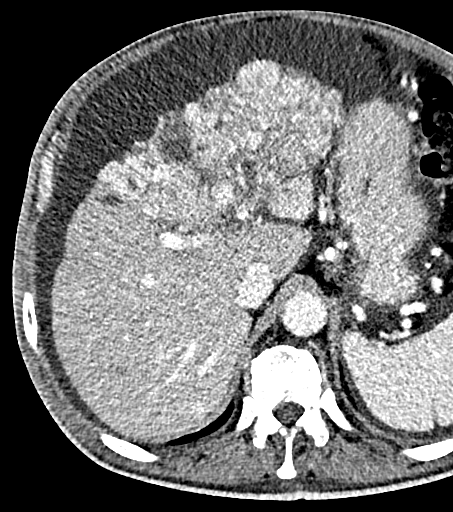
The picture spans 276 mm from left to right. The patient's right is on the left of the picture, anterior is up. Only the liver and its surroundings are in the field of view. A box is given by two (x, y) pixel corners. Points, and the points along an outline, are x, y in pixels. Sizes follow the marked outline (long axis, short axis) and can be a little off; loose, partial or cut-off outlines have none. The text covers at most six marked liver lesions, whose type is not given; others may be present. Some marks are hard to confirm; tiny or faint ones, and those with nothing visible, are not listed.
CT abdomen with intravenous contrast, portal venous phase, axial image, narrow liver window (level 50, width 150 HU).
{"findings": "This slice shows a large lesion with heterogeneous enhancement mainly in the left lobe.", "appearance": "It is partially enhancing, ranging from about 35 to 110 HU. It could be a cluster of lesions or two adjacent lesions that have merged.", "position": "(265, 140).", "impression": "Large lesion with heterogeneous enhancement mainly in the left lobe on this slice."}